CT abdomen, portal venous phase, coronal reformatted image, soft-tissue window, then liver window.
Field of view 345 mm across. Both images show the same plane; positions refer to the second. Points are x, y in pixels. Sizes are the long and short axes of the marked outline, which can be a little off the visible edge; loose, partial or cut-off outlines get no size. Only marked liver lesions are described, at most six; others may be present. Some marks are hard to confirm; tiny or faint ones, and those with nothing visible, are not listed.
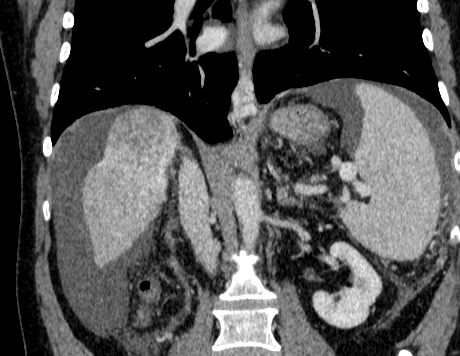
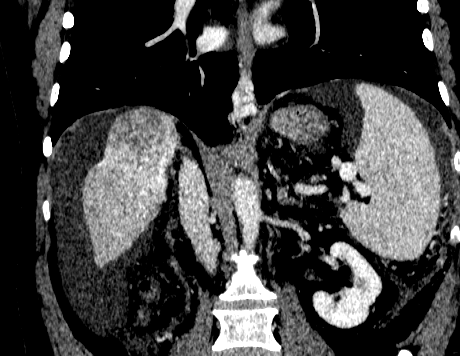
Description: This plane shows a hypoattenuating mass in the right liver lobe, abutting the liver capsule, about 5.4 x 4.2 cm. It measures about 90 HU against about 120 HU in the liver around it. It shows heterogeneous contrast enhancement, from about 55 to 125 HU.
Impression: Hypoattenuating mass in the right liver lobe, up to 5.4 cm here.